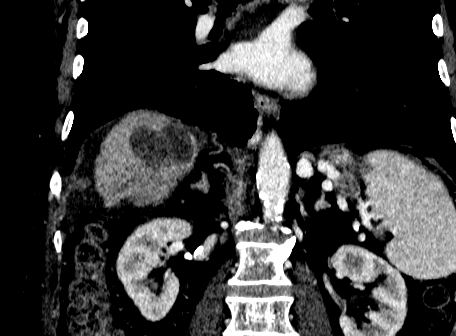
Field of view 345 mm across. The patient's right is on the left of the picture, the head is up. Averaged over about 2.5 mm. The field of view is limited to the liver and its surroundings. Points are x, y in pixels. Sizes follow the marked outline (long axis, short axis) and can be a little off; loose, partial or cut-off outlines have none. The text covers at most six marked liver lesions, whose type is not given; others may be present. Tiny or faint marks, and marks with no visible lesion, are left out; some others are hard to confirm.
CT of the liver with intravenous contrast, portal venous phase, coronal reformatted image, liver window, W 180 L 100.
On this image: Ovoid poorly enhancing, hypoattenuating mass lesion in the right lobe, about 50 by 34 mm. It measures about 45 HU against about 95 HU in the liver around it.
Summary: Ovoid poorly enhancing, hypoattenuating mass lesion in the right lobe, up to 5.0 cm here.